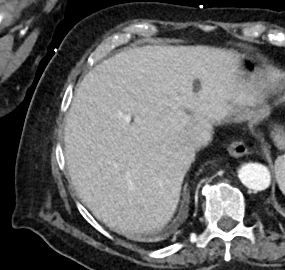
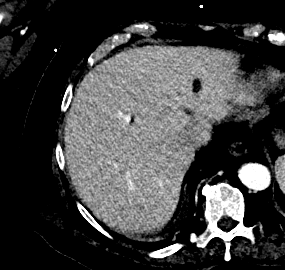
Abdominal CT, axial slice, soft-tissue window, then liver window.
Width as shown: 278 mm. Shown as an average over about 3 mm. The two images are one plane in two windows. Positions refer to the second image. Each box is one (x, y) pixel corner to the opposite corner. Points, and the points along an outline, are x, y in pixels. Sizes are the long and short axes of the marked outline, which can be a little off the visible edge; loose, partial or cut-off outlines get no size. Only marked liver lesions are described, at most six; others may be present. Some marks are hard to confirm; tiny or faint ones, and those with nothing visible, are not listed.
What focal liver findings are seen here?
There is a hypoattenuating lesion in the left hepatic lobe, measuring about 14 by 10 mm.
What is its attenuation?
It is hypoattenuating to the liver parenchyma by about 95 HU (20 versus 115 HU). Its margin is well defined.
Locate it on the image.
It lies within (192, 79) to (201, 92).